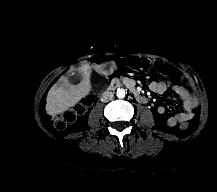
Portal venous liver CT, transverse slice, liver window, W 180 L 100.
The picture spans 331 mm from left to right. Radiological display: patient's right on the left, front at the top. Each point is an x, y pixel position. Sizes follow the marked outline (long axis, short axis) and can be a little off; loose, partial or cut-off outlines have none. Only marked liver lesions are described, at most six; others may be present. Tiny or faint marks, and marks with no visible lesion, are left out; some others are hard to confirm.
FINDINGS: This slice shows two marked areas that join into one lesion outside it. (1a) Hypoattenuating, poorly enhancing part, mostly in the right hepatic lobe, at (74, 77). It is larger on the slices above. (1b) Rounded hypoattenuating part, in the liver, at (108, 67). This slice passes near its lower end. Part 1a's attenuation is about 50 HU; the adjacent liver is about 100 HU. It could be a cluster of lesions or two adjacent lesions that have merged.